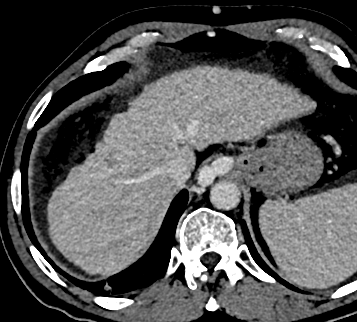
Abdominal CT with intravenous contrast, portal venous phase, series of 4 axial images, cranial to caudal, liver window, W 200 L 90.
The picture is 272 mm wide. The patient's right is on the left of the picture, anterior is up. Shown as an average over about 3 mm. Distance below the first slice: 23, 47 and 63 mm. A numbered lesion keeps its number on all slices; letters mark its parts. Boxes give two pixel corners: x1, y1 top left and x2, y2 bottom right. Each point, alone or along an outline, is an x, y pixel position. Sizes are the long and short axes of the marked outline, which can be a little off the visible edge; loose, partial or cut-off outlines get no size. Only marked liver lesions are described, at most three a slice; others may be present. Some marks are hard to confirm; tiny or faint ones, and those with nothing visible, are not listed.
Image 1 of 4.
No marked lesion here. Liver attenuation is about 110 HU.
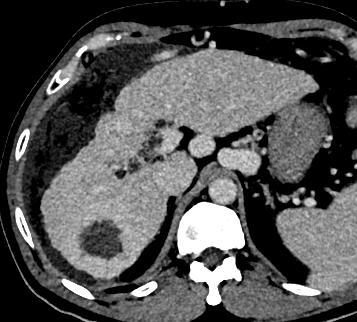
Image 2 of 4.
(1) This slice shows a rounded hypoattenuating mass in the right liver lobe, toward the back. It is larger on the slices below. It is hypoattenuating to the liver parenchyma by about 85 HU (35 versus 120 HU). It is well defined. It lies at (103, 238).
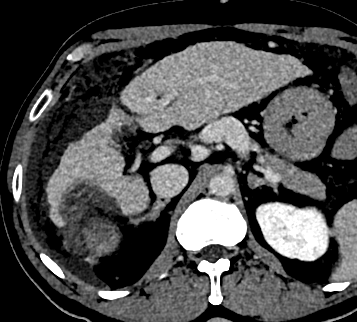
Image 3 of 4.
(1) A rounded hypoattenuating lesion is seen in the right lobe, toward the back, subcapsular; it measures about 57 by 48 mm on this slice. It is hypoattenuating to the liver parenchyma by about 60 HU (45 versus 105 HU). It enhances only in part, measuring from about 10 to 75 HU. Its bounding box is x1=61 y1=185 x2=120 y2=255.
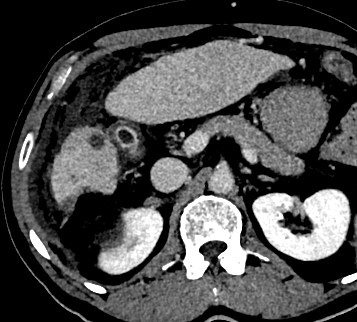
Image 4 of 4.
(2) Hypoattenuating lesion in the right lobe, about 13 by 12 mm. Its attenuation is about 35 HU; the adjacent liver is about 100 HU. It is well circumscribed. Location on the image: x1=89 y1=133 x2=104 y2=149.
Summary: Two marked liver lesions are seen on these slices in the right lobe.